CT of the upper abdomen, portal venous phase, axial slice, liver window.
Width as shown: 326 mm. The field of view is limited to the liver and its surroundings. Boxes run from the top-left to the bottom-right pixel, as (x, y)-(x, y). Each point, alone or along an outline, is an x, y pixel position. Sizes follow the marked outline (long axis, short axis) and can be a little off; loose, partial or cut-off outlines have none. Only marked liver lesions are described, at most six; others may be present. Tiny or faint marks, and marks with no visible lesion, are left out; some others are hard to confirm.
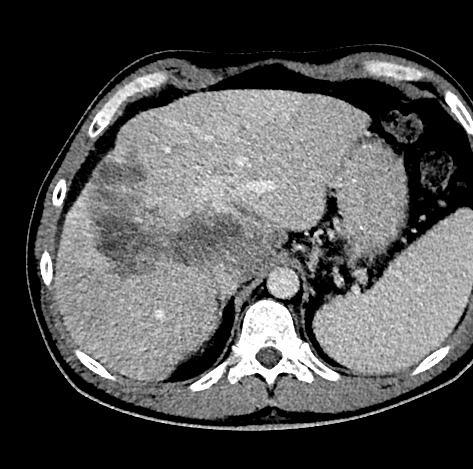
A hypoattenuating, poorly enhancing mass is seen in the liver; it measures about 13.2 x 7.1 cm overall on this slice. It is hypoattenuating to the liver parenchyma by about 35 HU (50 versus 85 HU). It may consist of adjoining lesions. Its edge follows (132, 153) (146, 173) (132, 191) (136, 201) (130, 212) (135, 222) (146, 230) (169, 233) (205, 208) (231, 215) (274, 236) (259, 266) (241, 274) (221, 262) (200, 268) (162, 254) (151, 260) (147, 271) (118, 273) (97, 248) (92, 180) (100, 164) (123, 163).